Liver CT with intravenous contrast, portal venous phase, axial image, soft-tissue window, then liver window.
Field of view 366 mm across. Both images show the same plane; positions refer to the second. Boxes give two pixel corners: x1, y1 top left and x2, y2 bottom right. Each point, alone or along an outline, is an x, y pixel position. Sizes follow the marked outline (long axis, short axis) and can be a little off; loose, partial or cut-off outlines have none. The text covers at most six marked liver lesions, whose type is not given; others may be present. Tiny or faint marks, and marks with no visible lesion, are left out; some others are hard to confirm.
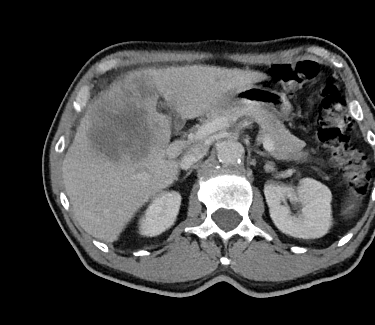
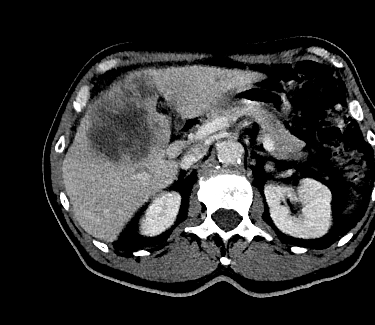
Description: There is a poorly enhancing, hypoattenuating mass lesion mostly in the right hepatic lobe, measuring about 92 x 74 mm. It measures about 45 HU against about 85 HU in the liver around it. Its outline runs through 135,75 143,75 156,90 156,95 153,98 145,100 143,103 149,118 160,127 160,141 141,161 117,165 97,155 91,148 87,137 90,126 88,113 92,105 104,95 115,92 122,80.
Conclusion: Poorly enhancing, hypoattenuating mass lesion mostly in the right hepatic lobe, up to 9.2 cm here.